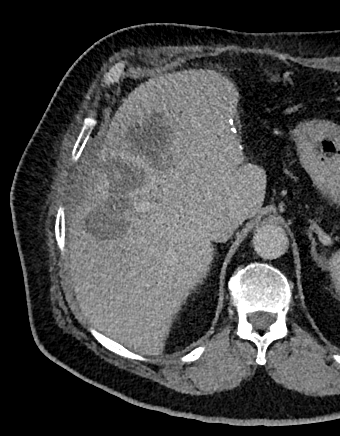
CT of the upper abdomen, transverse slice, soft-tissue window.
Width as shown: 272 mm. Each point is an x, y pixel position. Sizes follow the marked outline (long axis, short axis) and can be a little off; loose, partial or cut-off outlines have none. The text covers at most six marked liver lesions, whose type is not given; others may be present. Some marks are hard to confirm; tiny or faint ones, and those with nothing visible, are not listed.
- Findings: One marked liver lesion appears as two separate parts on this slice. (1a) Lobulated hypoattenuating part, 69 x 46 mm overall, in the right hepatic lobe, at (109, 218). (1b) 48 x 40 mm hypoattenuating part in the liver, at (149, 138).
- Appearance: Part 1a's attenuation is about 30 HU; the adjacent liver is about 60 HU. It may consist of adjoining lesions.